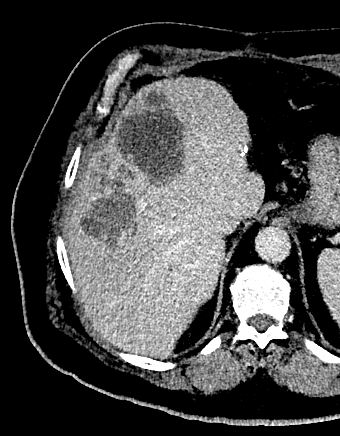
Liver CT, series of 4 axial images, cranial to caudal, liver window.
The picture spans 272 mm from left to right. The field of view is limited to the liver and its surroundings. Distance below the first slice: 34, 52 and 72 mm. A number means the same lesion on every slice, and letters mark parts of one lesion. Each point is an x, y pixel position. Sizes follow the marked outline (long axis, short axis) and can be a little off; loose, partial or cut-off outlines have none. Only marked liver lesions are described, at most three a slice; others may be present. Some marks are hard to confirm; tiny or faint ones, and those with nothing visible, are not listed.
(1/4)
One marked liver lesion appears as two separate parts on this slice. (1a) Ovoid hypoattenuating part, 76 by 55 mm, in the liver, at (150, 139). (1b) Lobulated hypoattenuating part in the right lobe, 74 by 44 mm overall, at (108, 217). Part 1a's attenuation is about 15 HU; the adjacent liver is about 65 HU.
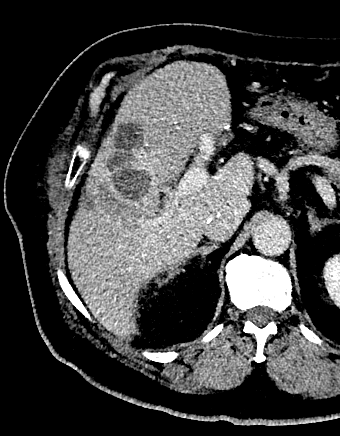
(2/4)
(1) A large hypoattenuating lesion is seen in the right lobe. This slice passes near its lower end. It is hypoattenuating to the liver parenchyma by about 40 HU (20 versus 60 HU). It may consist of adjoining lesions. It lies at (131, 183).
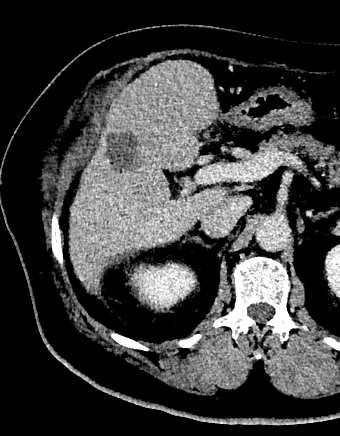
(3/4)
(1) This slice shows a rounded hypoattenuating lesion in the right liver lobe. This slice passes near its lower end. It measures about 20 HU against about 60 HU in the liver around it. Location on the image: (123, 149).
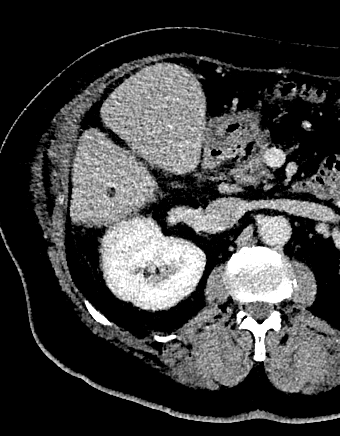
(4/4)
(2) Hypoattenuating focal lesion in the right liver lobe, about 8 mm. It is too small to characterize. It lies at (111, 192).
IMPRESSION: Two marked liver lesions are seen on these slices in the right lobe. The largest is 8.7 x 12.6 x 11.6 cm in extent (transverse x anteroposterior x craniocaudal), about 240 mL.